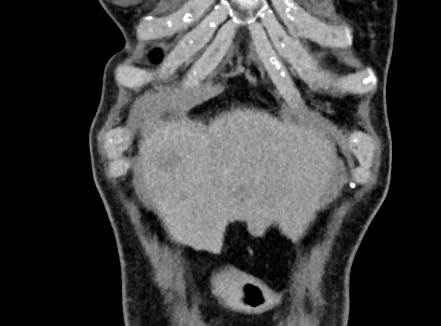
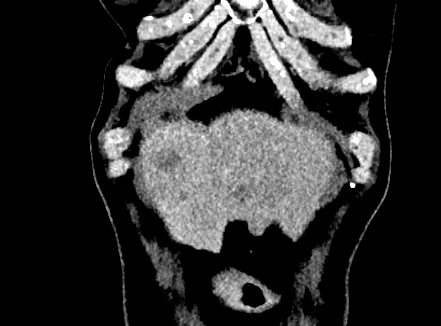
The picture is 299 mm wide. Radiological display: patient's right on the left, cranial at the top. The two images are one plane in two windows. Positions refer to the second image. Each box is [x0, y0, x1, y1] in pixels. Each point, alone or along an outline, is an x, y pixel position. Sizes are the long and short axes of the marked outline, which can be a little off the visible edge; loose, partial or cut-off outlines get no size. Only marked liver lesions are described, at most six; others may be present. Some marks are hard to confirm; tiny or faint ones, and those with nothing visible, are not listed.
CT of the upper abdomen, portal venous phase, coronal reformatted image, shown in an abdominal window and a narrow liver window.
At least two marked liver lesions are seen on this plane. (1) Round hypoattenuating lesion, 15 by 13 mm, in the left liver lobe, within [158, 152, 178, 169]. (2) Round hypoattenuating focal lesion, 13 by 12 mm, in the left liver lobe, within [233, 184, 250, 203]. Lesion 1 is hypoattenuating to the liver parenchyma by about 30 HU (70 versus 100 HU).